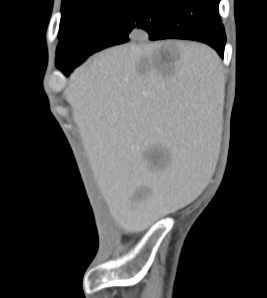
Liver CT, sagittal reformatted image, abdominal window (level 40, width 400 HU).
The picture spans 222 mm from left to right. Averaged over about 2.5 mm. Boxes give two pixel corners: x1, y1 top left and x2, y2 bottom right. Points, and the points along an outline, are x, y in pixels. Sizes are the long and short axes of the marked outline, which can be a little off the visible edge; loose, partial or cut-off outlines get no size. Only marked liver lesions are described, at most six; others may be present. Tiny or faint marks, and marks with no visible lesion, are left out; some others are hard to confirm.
{"findings": "This plane shows at least three marked liver lesions. (1) 39 by 26 mm oval hypoattenuating lesion in the right liver lobe, within x1=137 y1=45 x2=180 y2=76. (2) 26 by 23 mm hypoattenuating focal lesion in the right lobe, within x1=142 y1=145 x2=171 y2=171. (3) Ovoid hypoattenuating lesion, 19 by 13 mm, in the right lobe, within x1=131 y1=186 x2=151 y2=203.", "appearance": "Lesion 1 is hypoattenuating to the liver parenchyma by about 45 HU (50 versus 95 HU).", "impression": "Multiple liver lesions in the right lobe, up to 3.9 cm here. All are hypoattenuating to the liver."}